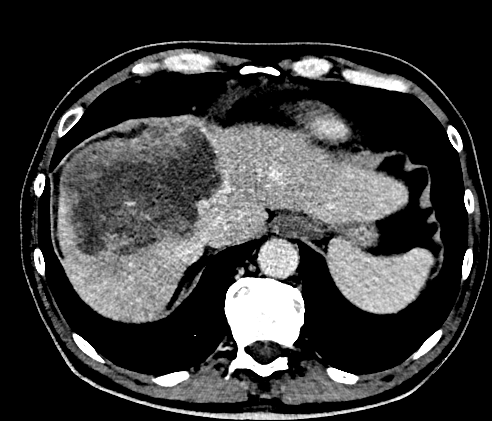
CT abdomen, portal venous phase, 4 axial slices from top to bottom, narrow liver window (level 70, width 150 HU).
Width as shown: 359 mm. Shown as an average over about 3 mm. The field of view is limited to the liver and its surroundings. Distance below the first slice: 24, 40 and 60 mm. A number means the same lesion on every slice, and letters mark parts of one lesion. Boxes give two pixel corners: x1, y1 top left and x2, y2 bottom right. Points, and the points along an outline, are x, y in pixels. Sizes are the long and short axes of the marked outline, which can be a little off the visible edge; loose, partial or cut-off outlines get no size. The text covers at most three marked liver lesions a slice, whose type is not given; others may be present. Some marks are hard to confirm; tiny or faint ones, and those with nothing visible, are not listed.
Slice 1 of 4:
(1) A poorly enhancing, hypoattenuating mass lesion is seen mainly in the right lobe; it measures about 12.5 x 9.6 cm on this slice. It measures about 40 HU against about 90 HU in the liver around it. Its bounding box is x1=64 y1=122 x2=221 y2=254.
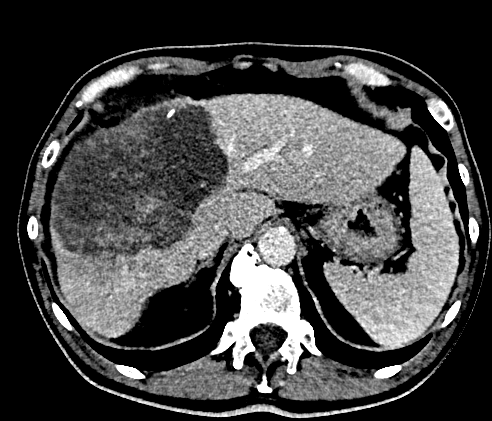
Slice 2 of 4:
(1) Ovoid poorly enhancing, hypoattenuating mass mostly in the right hepatic lobe, about 14.4 x 10.1 cm. It measures about 35 HU against about 85 HU in the liver around it. Location on the image: x1=53 y1=104 x2=227 y2=257.
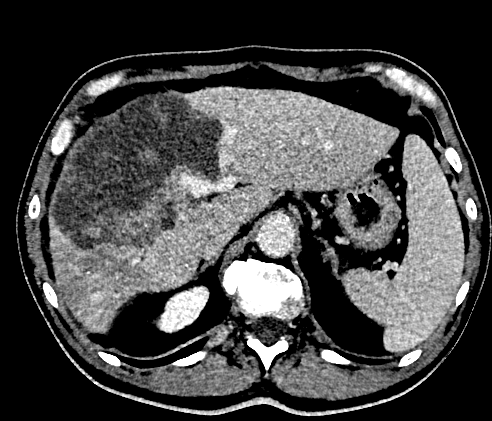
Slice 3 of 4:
(1) This slice shows a lobulated poorly enhancing, hypoattenuating mass mostly in the right hepatic lobe, about 14.4 x 9.4 cm overall. It is hypoattenuating to the liver parenchyma by about 55 HU (35 versus 90 HU). It may consist of adjoining lesions. It lies within x1=52 y1=94 x2=221 y2=268.
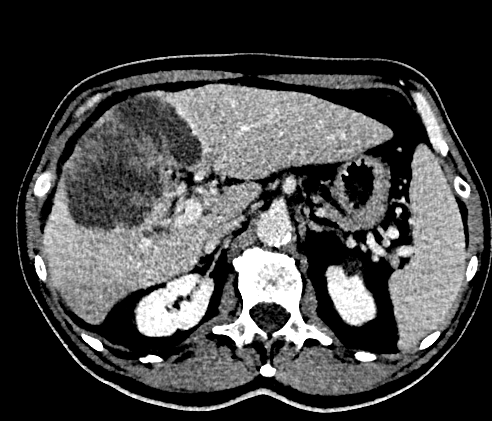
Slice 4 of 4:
(1) Hypoattenuating mass mainly in the right lobe, about 11.0 x 7.2 cm. It is hypoattenuating to the liver parenchyma by about 55 HU (35 versus 90 HU). It is well circumscribed. Position: x1=64 y1=97 x2=201 y2=229.
IMPRESSION: The scan holds one marked liver lesion in the right lobe. It is 12.9 x 13.1 x 13.6 cm in extent (transverse x anteroposterior x craniocaudal), about 820 mL.